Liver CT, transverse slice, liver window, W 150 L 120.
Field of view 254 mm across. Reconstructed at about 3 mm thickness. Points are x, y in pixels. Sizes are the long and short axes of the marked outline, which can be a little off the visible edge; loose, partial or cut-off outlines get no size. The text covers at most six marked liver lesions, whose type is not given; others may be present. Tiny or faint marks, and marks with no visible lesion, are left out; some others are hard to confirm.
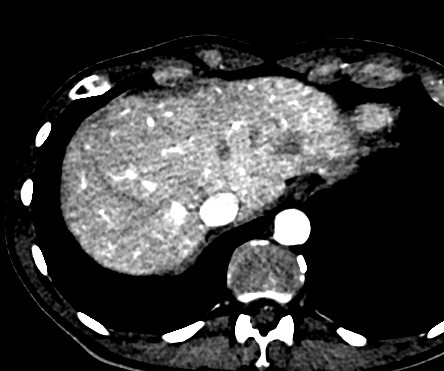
Ovoid markedly hyperattenuating lesion in the right lobe. It is larger on the slices above. It lies at (176, 212).